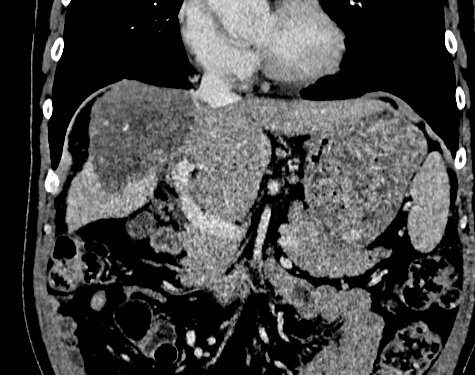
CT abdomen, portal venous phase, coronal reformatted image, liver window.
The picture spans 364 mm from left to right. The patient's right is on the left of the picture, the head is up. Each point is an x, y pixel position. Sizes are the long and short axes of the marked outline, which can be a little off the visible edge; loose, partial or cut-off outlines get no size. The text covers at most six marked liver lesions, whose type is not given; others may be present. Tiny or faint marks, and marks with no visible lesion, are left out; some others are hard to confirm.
FINDINGS: Large poorly enhancing, hypoattenuating mass in the right lobe, subcapsular. It measures about 45 HU against about 80 HU in the liver around it. It lies at (129, 140).
Impression: Large poorly enhancing, hypoattenuating mass in the right lobe on this plane.